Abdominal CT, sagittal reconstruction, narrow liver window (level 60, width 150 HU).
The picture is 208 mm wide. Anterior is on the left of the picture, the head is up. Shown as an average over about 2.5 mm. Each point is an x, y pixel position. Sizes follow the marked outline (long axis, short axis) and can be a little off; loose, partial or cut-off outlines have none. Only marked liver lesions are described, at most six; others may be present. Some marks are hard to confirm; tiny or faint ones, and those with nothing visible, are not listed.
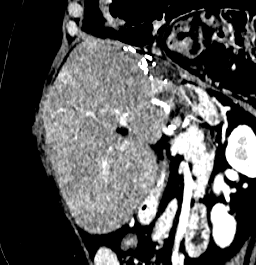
- Findings: A hyperattenuating lesion is seen in the liver.
- Appearance: It is hyperattenuating to the liver parenchyma by about 20 HU (95 versus 75 HU).
- Position: (63, 77).
- Impression: Hyperattenuating lesion in the liver on this plane.